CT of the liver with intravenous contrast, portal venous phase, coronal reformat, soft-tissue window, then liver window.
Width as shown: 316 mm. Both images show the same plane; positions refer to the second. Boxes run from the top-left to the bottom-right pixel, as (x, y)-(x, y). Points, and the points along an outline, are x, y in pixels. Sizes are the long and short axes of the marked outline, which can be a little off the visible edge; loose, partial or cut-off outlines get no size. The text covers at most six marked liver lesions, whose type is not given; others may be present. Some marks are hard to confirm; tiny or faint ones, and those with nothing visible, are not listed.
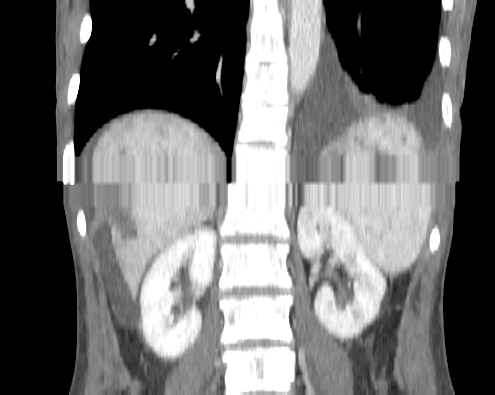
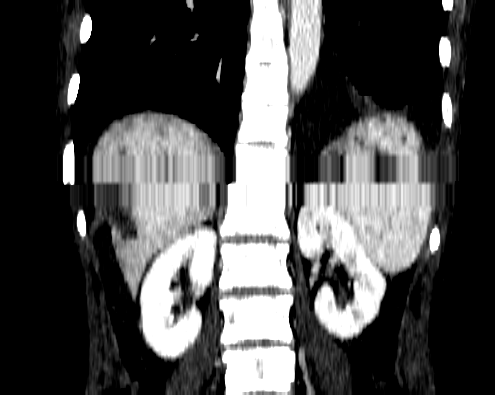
FINDINGS: This plane shows two marked liver lesions. (1) Hypoattenuating lesion in the right lobe, at (117, 206). (2) 0.4 cm hypoattenuating lesion in the right liver lobe, within (120, 150)-(125, 154). At this size, lesion 2 is too small to characterize. Lesion 1 measures about 60 HU against about 155 HU in the liver around it. It shows heterogeneous contrast enhancement, from about 45 to 115 HU.
Conclusion: Multiple liver lesions in the right lobe.